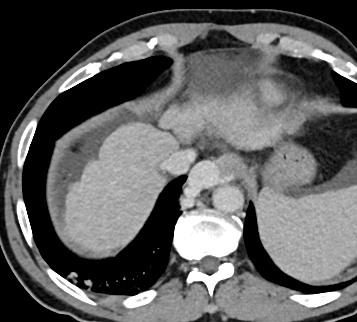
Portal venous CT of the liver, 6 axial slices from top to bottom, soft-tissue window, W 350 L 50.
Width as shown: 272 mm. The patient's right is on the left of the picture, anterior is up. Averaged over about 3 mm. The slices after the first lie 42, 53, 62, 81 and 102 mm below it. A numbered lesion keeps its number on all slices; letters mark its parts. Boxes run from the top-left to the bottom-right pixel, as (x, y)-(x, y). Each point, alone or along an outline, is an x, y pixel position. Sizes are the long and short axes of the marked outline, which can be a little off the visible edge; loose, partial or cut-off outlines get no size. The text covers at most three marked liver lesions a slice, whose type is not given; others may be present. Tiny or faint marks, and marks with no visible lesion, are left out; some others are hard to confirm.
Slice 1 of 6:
No focal liver lesion is marked on this slice. Liver attenuation is about 105 HU.
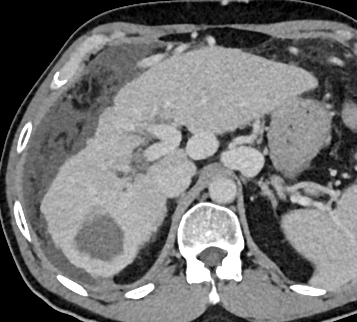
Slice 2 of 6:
(1) There is a round hypoattenuating lesion in the right hepatic lobe, toward the back, measuring about 35 by 32 mm. Its attenuation is about 40 HU; the adjacent liver is about 115 HU. It is well defined. It lies within (77, 217)-(120, 258).
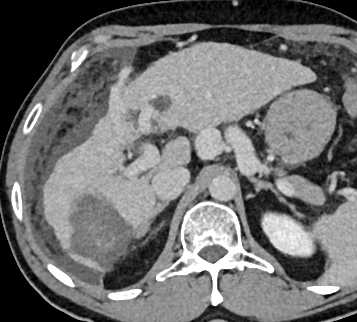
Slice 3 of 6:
Two marked liver lesions are seen on this slice. (1) Hypoattenuating, poorly enhancing mass lesion, in the right lobe, toward the back, at (99, 236). (2) 15 by 12 mm hypoattenuating lesion in the liver, within (151, 96)-(170, 111). Lesion 1's attenuation is about 45 HU; the adjacent liver is about 105 HU.
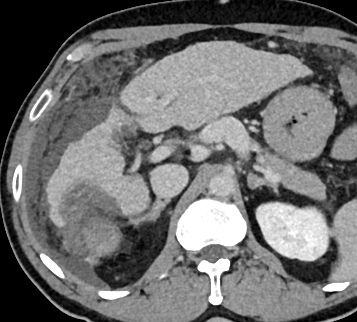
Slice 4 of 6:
(1) This slice shows a rounded hypoattenuating lesion in the right lobe, posteriorly, subcapsular, about 57 by 48 mm. It measures about 45 HU against about 105 HU in the liver around it. It enhances only in part, measuring from about 10 to 75 HU. Location on the image: (61, 185)-(120, 255).
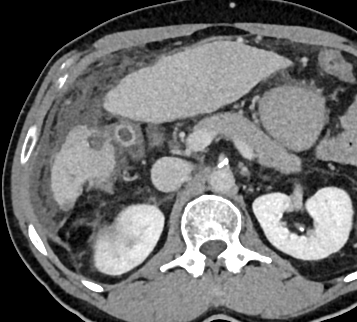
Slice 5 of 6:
(3) This slice shows a round hypoattenuating focal lesion in the right hepatic lobe, about 14 by 14 mm. It is hypoattenuating to the liver parenchyma by about 65 HU (35 versus 100 HU). Its margin is well defined. Location on the image: (87, 133)-(105, 150).
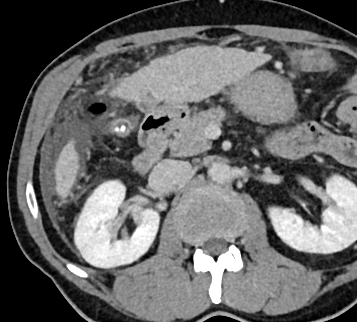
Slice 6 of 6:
(4) This slice shows an oval hypoattenuating focal lesion in the liver, about 13 by 10 mm. It measures about 85 HU against about 110 HU in the liver around it. Position: (140, 92)-(154, 108).
IMPRESSION: Four liver lesions are marked in the scan.